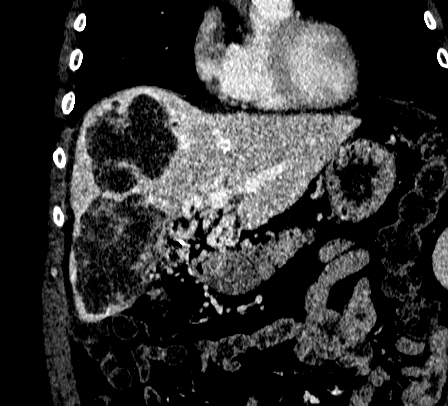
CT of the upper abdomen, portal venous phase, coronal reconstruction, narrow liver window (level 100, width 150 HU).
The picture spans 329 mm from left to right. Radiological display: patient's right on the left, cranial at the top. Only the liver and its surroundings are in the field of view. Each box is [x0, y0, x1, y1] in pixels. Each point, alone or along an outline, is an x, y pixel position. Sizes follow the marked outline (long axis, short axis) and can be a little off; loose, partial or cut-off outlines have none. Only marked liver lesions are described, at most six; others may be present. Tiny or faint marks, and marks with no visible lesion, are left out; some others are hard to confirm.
One marked liver lesion appears as two separate parts on this plane. (1a) 94 x 69 mm hypoattenuating part in the right liver lobe, within [72, 193, 167, 312]. (1b) 77 x 66 mm hypoattenuating part mostly in the right hepatic lobe, within [86, 95, 176, 194]. Part 1a measures about 45 HU against about 115 HU in the liver around it. It enhances only in part.